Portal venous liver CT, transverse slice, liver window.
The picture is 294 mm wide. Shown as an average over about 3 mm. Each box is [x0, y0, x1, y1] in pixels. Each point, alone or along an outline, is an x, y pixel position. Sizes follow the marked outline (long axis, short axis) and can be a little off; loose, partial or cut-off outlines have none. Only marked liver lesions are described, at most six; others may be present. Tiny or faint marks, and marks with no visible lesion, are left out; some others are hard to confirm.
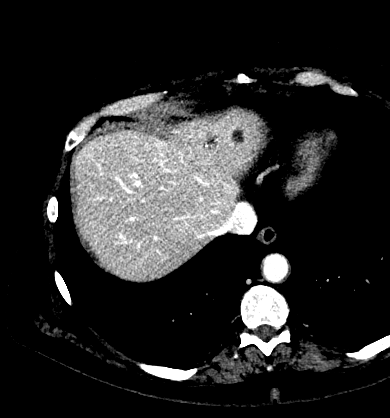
{"findings": "This slice shows two marked liver lesions. (1) 10 by 8 mm hypoattenuating lesion in the left hepatic lobe, outline 236,130 242,133 242,140 239,142 234,141 232,137 234,131. (2) Hypoattenuating lesion, in the liver, at (210, 142).", "appearance": "Lesion 1's attenuation is about 25 HU; the adjacent liver is about 105 HU. It is well circumscribed.", "impression": "Two liver lesions on this slice."}